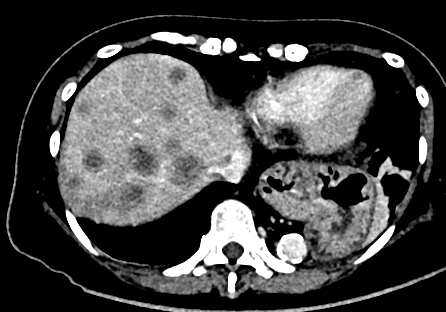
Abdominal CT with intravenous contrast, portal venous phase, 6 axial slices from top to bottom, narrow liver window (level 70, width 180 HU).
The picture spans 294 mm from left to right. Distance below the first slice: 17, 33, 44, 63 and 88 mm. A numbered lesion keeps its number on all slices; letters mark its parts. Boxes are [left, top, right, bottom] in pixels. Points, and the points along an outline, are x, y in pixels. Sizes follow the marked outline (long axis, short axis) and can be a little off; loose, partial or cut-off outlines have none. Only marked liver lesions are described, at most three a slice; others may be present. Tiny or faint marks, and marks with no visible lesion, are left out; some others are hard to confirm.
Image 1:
Eight marked liver lesions are seen on this slice. (1) Hypoattenuating lesion in the right hepatic lobe, at (125, 199). This slice passes near its upper end. (2) Lobulated hypoattenuating lesion in the liver, 3.5 x 2.5 cm overall, within [166, 140, 205, 188]. (3) Rounded poorly enhancing, hypoattenuating focal lesion, 2.3 x 2.0 cm, in the right lobe, within [129, 144, 160, 176]. Lesion 1 is hypoattenuating to the liver parenchyma by about 25 HU (65 versus 90 HU).
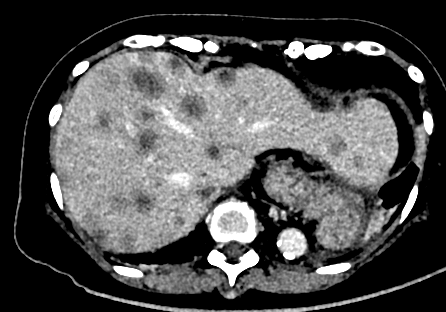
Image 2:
There are at least 16 marked areas on this slice; they are parts of at least 12 liver lesions. (1a) Hypoattenuating part, in the right hepatic lobe, at (139, 200). (4a) Ovoid hypoattenuating, poorly enhancing part, 2.6 x 1.7 cm, in the liver, within [129, 67, 165, 97]. (1b) Hypoattenuating part, in the right lobe, toward the back, at (91, 223). Part 1a is hypoattenuating to the liver parenchyma by about 25 HU (70 versus 95 HU). It enhances only in part, measuring from about 35 to 85 HU.
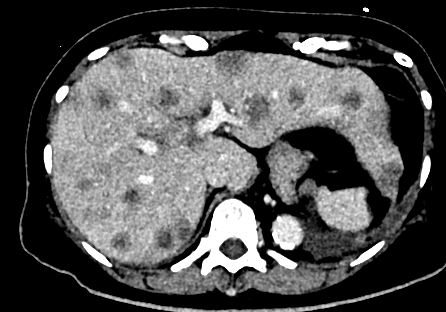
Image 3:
This slice shows at least 14 marked areas, which belong to at least 11 liver lesions. (1a) Hypoattenuating part, 2.8 x 1.8 cm, in the liver, within [153, 217, 193, 250]. (5) Rounded hypoattenuating, poorly enhancing lesion, 2.2 x 2.0 cm, in the liver, within [242, 93, 271, 124]. (6) Hypoattenuating, poorly enhancing lesion, 2.2 x 1.8 cm, in the left hepatic lobe, within [215, 51, 247, 78]. Part 1a measures about 60 HU against about 100 HU in the liver around it. It is partially enhancing, ranging from about 25 to 85 HU.
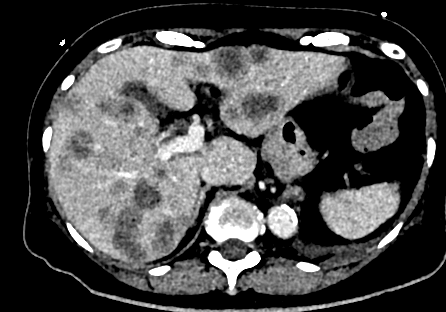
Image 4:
There are ten marked areas on this slice; they are parts of eight liver lesions. (1a) Lobulated hypoattenuating part in the right liver lobe, posteriorly, at (124, 219). (7) Hypoattenuating lesion, in the right liver lobe, at (81, 146). (6) 3.7 x 2.3 cm hypoattenuating lesion in the left hepatic lobe, within [212, 46, 267, 79]. Part 1a's attenuation is about 60 HU; the adjacent liver is about 100 HU. It is partially enhancing, ranging from about 30 to 100 HU.
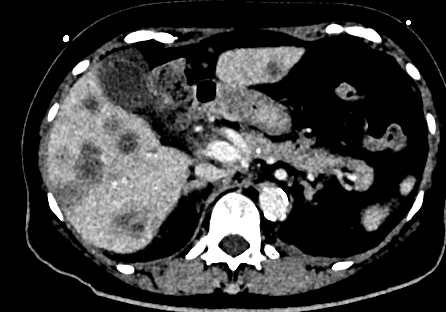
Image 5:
This slice shows five marked liver lesions. (7) Lobulated hypoattenuating lesion in the right lobe, at (87, 168). (1) Hypoattenuating focal lesion, in the right liver lobe, toward the back, at (133, 221). It is larger on the slices above. (8) 2.9 x 1.6 cm hypoattenuating lesion in the right hepatic lobe, within [103, 115, 139, 153]. Lesion 7 measures about 60 HU against about 100 HU in the liver around it. It enhances only in part, measuring from about 30 to 85 HU.
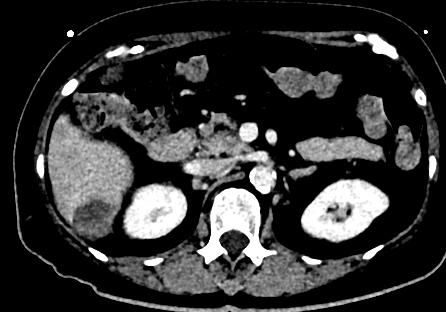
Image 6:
(7) This slice shows a round poorly enhancing, hypoattenuating focal lesion in the right liver lobe, posteriorly, subcapsular, about 2.9 x 2.6 cm. It measures about 40 HU against about 95 HU in the liver around it. Its bounding box is [72, 197, 113, 235].
Impression: The scan holds more than 15 marked liver lesions in both lobes.